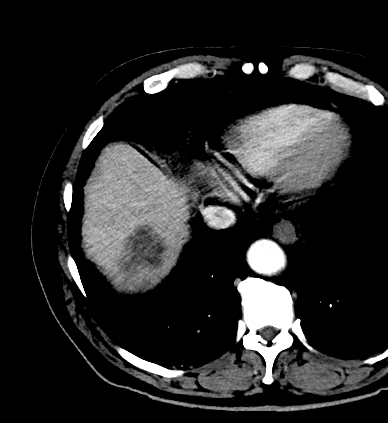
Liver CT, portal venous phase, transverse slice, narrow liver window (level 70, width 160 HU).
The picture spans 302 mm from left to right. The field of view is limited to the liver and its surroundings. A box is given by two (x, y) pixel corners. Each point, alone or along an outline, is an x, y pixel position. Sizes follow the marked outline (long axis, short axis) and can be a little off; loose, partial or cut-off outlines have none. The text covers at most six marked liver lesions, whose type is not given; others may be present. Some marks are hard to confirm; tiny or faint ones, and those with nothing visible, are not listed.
This slice shows a hypoattenuating, poorly enhancing lesion in the right hepatic lobe. Its attenuation is about 40 HU; the adjacent liver is about 80 HU. It lies at (145, 246).